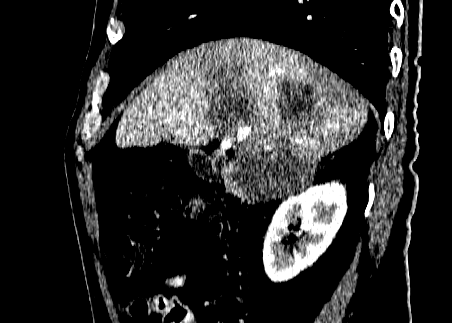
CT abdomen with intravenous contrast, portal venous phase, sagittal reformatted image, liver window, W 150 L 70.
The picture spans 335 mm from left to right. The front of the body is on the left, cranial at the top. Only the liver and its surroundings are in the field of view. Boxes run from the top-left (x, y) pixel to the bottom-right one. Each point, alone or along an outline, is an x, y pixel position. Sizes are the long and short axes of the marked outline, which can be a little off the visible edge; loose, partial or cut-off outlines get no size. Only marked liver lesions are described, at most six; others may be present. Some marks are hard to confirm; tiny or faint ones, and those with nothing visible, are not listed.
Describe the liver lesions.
One marked liver lesion appears as three separate parts on this plane. (1a) Large poorly enhancing, hypoattenuating part, in the right hepatic lobe, abutting the liver capsule, at (266, 166). (1b) Large poorly enhancing, hypoattenuating part, in the right liver lobe, at (229, 104). (1c) 35 by 32 mm rounded hypoattenuating, poorly enhancing part in the right hepatic lobe, posteriorly, outline 283,79 295,79 296,81 303,81 304,83 307,83 312,87 315,97 314,108 312,112 301,122 283,124 280,120 277,108 278,85.
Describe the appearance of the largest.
Part 1a's attenuation is about 45 HU; the adjacent liver is about 85 HU.